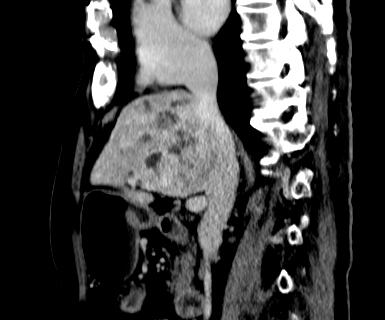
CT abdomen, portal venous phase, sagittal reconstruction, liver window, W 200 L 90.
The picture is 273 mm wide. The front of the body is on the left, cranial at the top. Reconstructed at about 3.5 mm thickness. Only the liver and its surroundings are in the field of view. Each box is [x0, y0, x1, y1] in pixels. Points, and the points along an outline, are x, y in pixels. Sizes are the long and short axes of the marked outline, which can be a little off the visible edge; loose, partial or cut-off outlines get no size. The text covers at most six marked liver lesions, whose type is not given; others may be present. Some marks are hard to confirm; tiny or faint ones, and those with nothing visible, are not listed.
{"findings": "Large heterogeneously enhancing lesion in the liver.", "appearance": "Its values run from about 55 to 125 HU.", "position": "(156, 133).", "impression": "Large heterogeneously enhancing lesion in the liver on this plane."}